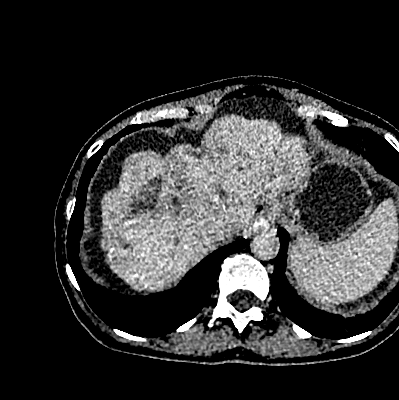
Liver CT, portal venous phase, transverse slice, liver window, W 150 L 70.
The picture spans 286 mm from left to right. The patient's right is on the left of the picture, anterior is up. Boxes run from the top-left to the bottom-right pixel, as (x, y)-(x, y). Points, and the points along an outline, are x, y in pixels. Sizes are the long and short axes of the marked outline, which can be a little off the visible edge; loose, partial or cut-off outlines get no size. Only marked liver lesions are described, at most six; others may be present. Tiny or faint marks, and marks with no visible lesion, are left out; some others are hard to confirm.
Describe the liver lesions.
There is a hypoattenuating mass mostly in the right hepatic lobe.
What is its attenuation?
Its attenuation is about 70 HU; the adjacent liver is about 90 HU. It is partially enhancing, ranging from about 30 to 100 HU.
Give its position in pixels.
It lies at (157, 191).